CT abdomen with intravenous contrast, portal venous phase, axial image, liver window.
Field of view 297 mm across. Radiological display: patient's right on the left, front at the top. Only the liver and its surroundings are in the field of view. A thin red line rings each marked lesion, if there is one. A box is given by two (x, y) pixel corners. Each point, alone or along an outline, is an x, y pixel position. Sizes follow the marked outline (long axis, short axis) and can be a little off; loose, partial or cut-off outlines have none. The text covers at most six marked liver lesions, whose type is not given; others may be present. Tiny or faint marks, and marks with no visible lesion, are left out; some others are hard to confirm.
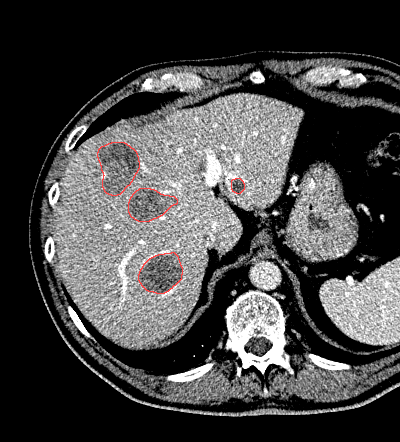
{"findings": "Four focal liver lesions are marked on this slice. (1) Poorly enhancing, hypoattenuating lesion, 39 x 31 mm, in the right lobe, at (119, 162). (2) Poorly enhancing, hypoattenuating mass, 33 x 26 mm, in the right hepatic lobe, at (159, 274). (3) 36 x 24 mm poorly enhancing, hypoattenuating lesion mostly in the right hepatic lobe, at (146, 204). (4) 10 x 9 mm rounded hypoattenuating lesion in the left lobe, at (237, 185).", "appearance": "Lesion 1 measures about 50 HU against about 85 HU in the liver around it.", "impression": "Multiple liver lesions in both lobes, up to 3.9 cm here. All are hypoattenuating to the liver."}